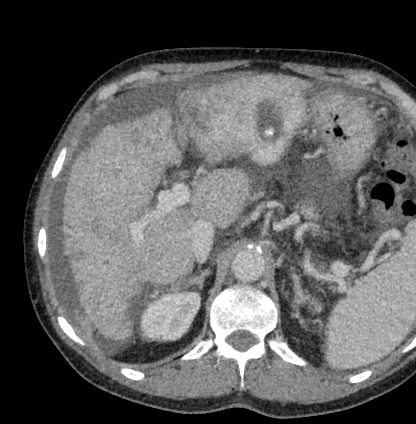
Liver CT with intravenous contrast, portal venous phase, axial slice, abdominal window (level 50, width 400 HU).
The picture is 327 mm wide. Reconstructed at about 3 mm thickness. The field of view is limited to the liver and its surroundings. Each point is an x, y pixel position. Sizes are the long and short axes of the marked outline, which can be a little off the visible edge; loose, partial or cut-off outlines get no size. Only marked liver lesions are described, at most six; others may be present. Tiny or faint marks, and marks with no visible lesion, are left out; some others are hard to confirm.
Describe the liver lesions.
Two focal liver lesions are marked on this slice. (1) 32 x 20 mm hypoattenuating lesion in the left hepatic lobe, at (269, 121). (2) Hypoattenuating lesion, in the left lobe, at (194, 113).
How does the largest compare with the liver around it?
Lesion 1 measures about 30 HU against about 105 HU in the liver around it. It enhances only in part, measuring from about 5 to 130 HU.